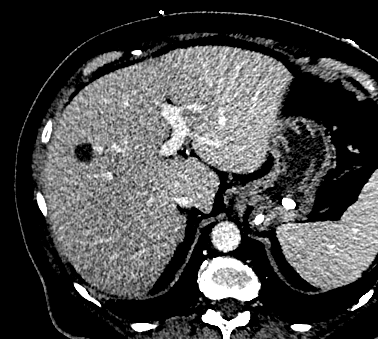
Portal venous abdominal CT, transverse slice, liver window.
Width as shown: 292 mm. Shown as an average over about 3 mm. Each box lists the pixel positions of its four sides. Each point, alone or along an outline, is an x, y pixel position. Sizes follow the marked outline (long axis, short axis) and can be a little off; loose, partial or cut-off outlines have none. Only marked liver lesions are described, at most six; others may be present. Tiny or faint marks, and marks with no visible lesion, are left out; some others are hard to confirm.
Findings: A round hypoattenuating lesion is seen in the right hepatic lobe; it measures about 15 x 15 mm on this slice. Its attenuation is about 5 HU; the adjacent liver is about 85 HU. Its margin is well defined. Position: left=75, top=143, right=93, bottom=161.
Impression: Round hypoattenuating lesion in the right hepatic lobe, up to 1.5 cm here.